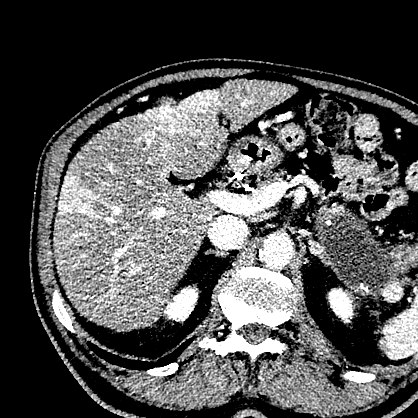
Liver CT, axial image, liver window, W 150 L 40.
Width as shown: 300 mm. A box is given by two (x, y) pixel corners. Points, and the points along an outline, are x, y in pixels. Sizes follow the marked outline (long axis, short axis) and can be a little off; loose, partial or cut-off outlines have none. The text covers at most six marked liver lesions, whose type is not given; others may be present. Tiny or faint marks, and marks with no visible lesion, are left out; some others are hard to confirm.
{"findings": "A hypoattenuating focal lesion is seen in the liver. This slice passes near its lower end.", "appearance": "It measures about 55 HU against about 85 HU in the liver around it.", "position": "(164, 103).", "impression": "Hypoattenuating focal lesion in the liver on this slice."}